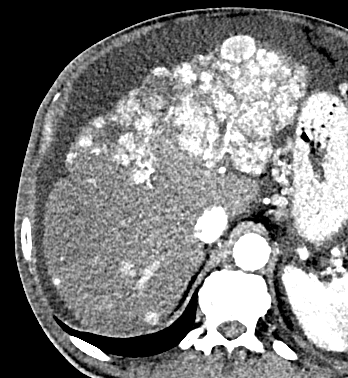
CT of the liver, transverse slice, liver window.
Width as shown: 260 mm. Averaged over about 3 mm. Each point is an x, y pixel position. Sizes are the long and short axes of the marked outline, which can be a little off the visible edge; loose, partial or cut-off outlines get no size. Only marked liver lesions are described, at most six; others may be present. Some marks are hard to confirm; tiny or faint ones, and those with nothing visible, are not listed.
FINDINGS: Three marked liver lesions are seen on this slice. (1) Large hyperattenuating lesion in the liver, at (226, 106). (2) 11 x 9 mm rounded hyperattenuating lesion in the right liver lobe, toward the back, at (152, 319). (3) Hyperattenuating lesion in the right hepatic lobe, posteriorly, at (55, 282). Lesion 1's attenuation is about 75 HU; the adjacent liver is about 30 HU. Its attenuation is heterogeneous. Its outline is notched, as when neighboring lesions touch.
IMPRESSION: Multiple liver lesions in both lobes. All are hyperattenuating to the liver.